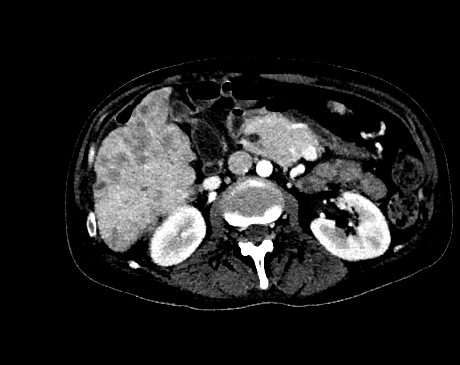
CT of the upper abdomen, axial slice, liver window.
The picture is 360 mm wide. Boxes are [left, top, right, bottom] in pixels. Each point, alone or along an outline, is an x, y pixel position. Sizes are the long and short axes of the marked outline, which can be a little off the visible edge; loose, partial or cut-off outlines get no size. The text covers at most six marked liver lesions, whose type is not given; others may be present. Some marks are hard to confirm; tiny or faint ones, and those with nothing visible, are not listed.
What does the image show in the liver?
Large slightly hypoattenuating mass lesion in the right lobe. It is larger on the slices above.
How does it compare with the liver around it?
It measures about 90 HU against about 100 HU in the liver around it. Its outline is notched, as when neighboring lesions touch.
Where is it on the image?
Location on the image: (142, 138).